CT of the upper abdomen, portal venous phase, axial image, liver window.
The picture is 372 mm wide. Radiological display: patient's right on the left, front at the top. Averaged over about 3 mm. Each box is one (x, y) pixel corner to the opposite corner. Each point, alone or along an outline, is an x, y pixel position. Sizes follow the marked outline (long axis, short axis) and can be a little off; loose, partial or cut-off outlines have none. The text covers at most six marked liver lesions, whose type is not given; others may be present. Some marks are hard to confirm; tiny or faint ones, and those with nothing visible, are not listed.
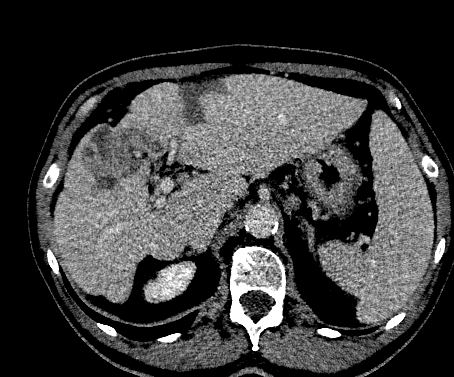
- Findings: This slice shows three marked areas that join into one lesion outside it. (1a) Lobulated hypoattenuating part, 66 x 53 mm overall, in the right liver lobe, outline 100,126 106,126 115,131 124,131 130,128 143,131 152,141 157,142 161,149 154,152 147,147 143,148 139,155 144,161 144,167 139,172 120,178 112,189 97,189 94,172 82,158 81,144 88,133. (1b) 34 x 21 mm hypoattenuating, poorly enhancing part in the liver, outline 187,82 196,85 202,95 202,101 196,109 199,113 200,118 198,121 195,122 190,122 185,118 184,109 180,106 177,99 179,91. (1c) Poorly enhancing, hypoattenuating part, in the left liver lobe, at (216, 86).
- Appearance: Part 1a's attenuation is about 65 HU; the adjacent liver is about 100 HU. Its outline is notched, as when neighboring lesions touch.